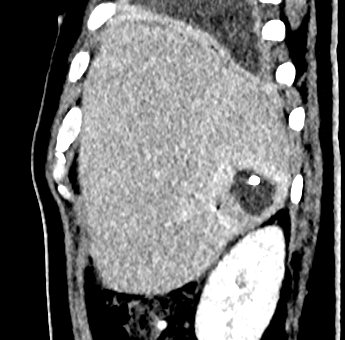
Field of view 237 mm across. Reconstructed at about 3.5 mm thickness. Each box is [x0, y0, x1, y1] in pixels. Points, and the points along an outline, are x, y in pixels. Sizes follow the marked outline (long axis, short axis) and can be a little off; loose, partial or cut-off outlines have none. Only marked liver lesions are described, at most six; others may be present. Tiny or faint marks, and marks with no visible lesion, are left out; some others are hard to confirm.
Liver CT, sagittal reconstruction, liver window.
FINDINGS: A heterogeneous mass lesion is seen in the right liver lobe, posteriorly. It contains markedly hyperattenuating material (over 1000 HU) at (254, 180). It lies at (246, 195).
Impression: Heterogeneous mass lesion in the right liver lobe.